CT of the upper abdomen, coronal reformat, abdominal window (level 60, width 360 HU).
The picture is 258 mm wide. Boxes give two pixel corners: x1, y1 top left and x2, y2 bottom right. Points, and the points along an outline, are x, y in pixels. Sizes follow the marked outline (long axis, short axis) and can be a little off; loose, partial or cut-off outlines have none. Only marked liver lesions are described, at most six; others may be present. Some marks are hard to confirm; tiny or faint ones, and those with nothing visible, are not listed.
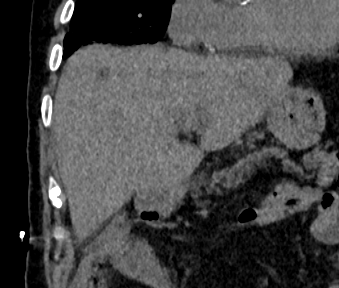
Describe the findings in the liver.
This plane shows a lesion in the right hepatic lobe, about 1.0 x 0.9 cm.
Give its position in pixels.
Its edge follows 103,67 107,68 108,70 108,78 106,79 99,78 98,75 98,71 100,68.